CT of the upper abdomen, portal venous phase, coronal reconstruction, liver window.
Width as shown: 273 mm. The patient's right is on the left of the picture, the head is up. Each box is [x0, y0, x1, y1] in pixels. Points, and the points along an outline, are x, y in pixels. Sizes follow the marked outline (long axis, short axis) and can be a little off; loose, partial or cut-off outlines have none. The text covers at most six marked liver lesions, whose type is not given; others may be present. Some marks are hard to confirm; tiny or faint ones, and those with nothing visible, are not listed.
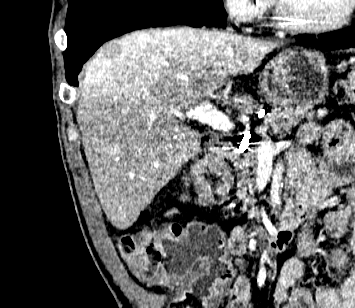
Two focal liver lesions are marked on this plane. (1) 16 by 13 mm rounded lesion in the right lobe, subcapsular, outline 110,42 119,45 120,51 119,54 113,59 105,59 101,51 103,45. (2) 5 mm hypoattenuating lesion in the liver, within [196, 78, 201, 83]. Lesion 2 is too small to characterize.